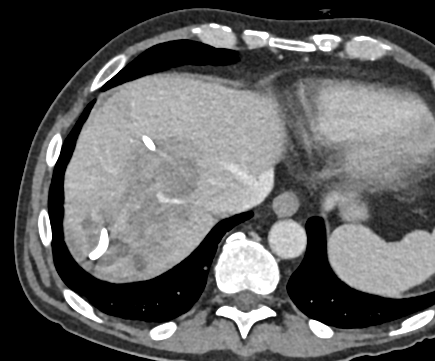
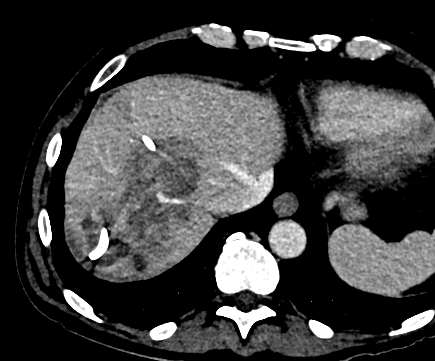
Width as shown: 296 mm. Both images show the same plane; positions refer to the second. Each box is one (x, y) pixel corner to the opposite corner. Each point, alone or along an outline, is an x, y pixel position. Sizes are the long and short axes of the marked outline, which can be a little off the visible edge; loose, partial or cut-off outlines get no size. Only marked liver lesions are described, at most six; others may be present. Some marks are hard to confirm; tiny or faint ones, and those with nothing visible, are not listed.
CT of the upper abdomen, portal venous phase, transverse slice, shown in an abdominal window and a narrow liver window.
Findings: One marked liver lesion appears as two separate parts on this slice. (1a) Lobulated hypoattenuating part, 104 by 55 mm overall, mainly in the right lobe, outline 172,137 197,150 200,178 187,199 192,207 190,218 171,226 162,251 150,255 142,271 134,271 124,263 100,266 97,258 108,244 128,230 122,194 125,171 133,152 142,148 157,154 161,145. (1b) Mildly hypoattenuating part in the right liver lobe, at (89, 239). Part 1a's attenuation is about 75 HU; the adjacent liver is about 105 HU. Its attenuation is heterogeneous, from about 40 to 105 HU. It may consist of adjoining lesions. It contains markedly hyperattenuating material (over 1000 HU) at (104, 251).